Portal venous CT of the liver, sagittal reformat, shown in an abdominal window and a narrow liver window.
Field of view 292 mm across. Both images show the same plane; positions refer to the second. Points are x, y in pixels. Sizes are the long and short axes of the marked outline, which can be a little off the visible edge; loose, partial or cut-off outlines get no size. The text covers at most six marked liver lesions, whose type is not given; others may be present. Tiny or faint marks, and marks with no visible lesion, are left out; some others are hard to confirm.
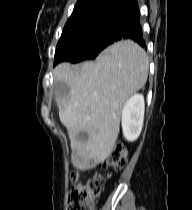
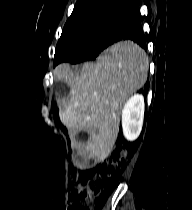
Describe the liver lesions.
This plane shows three marked areas that join into one lesion outside it. (1a) 4.0 x 2.7 cm oval hypoattenuating, poorly enhancing part in the right lobe, anteriorly, at (61, 90). (1b) Rounded hypoattenuating, poorly enhancing part, 2.3 x 2.0 cm, in the right liver lobe, at (81, 136). (1c) Hypoattenuating part in the right lobe, at (78, 158).
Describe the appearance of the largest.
Part 1a is hypoattenuating to the liver parenchyma by about 50 HU (50 versus 100 HU).